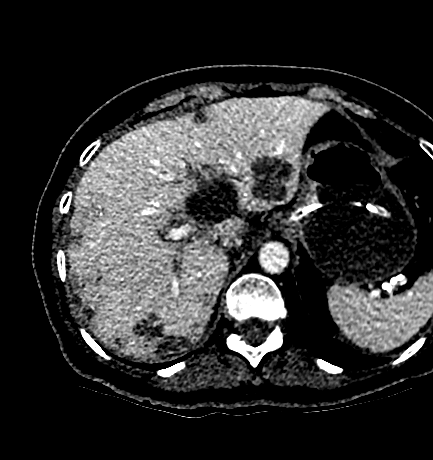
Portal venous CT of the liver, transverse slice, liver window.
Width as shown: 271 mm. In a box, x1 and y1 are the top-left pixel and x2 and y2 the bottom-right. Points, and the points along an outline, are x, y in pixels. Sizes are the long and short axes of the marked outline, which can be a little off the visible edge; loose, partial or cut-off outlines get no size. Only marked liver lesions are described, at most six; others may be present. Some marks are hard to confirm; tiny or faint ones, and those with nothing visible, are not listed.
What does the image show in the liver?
Seven focal liver lesions are marked on this slice. (1) Hypoattenuating lesion in the liver, at (212, 202). (2) Rounded hypoattenuating, poorly enhancing mass, 31 x 30 mm, in the liver, within x1=252 y1=157 x2=293 y2=201. (3) 18 x 16 mm round hypoattenuating, poorly enhancing focal lesion in the right liver lobe, posteriorly, within x1=134 y1=314 x2=162 y2=339. (4) Poorly enhancing, hypoattenuating focal lesion in the right liver lobe, posteriorly, subcapsular, at (165, 349). (5) Hypoattenuating lesion, in the left lobe, at (200, 116). It is larger on the slices below. (6) 6 mm hypoattenuating focal lesion in the right liver lobe, toward the back, within x1=84 y1=309 x2=92 y2=317. At this size, lesion 6 is too small to characterize.
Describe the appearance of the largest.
Lesion 1's attenuation is about 30 HU; the adjacent liver is about 120 HU. It enhances only in part.